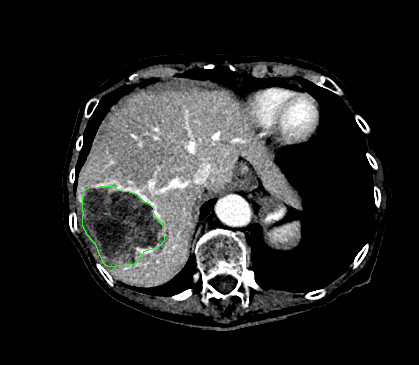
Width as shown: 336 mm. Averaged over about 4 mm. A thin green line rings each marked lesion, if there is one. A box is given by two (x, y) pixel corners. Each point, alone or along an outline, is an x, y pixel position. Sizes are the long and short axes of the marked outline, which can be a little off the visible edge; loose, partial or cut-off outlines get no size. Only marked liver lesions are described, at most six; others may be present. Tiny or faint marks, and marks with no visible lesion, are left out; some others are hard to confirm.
Liver CT, axial slice, narrow liver window (level 110, width 200 HU).
Hypoattenuating lesion in the right lobe, about 75 x 59 mm. It is hypoattenuating to the liver parenchyma by about 75 HU (55 versus 130 HU). It is heterogeneous, ranging from about 25 to 95 HU.